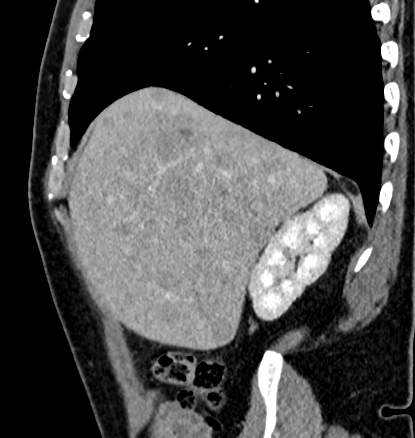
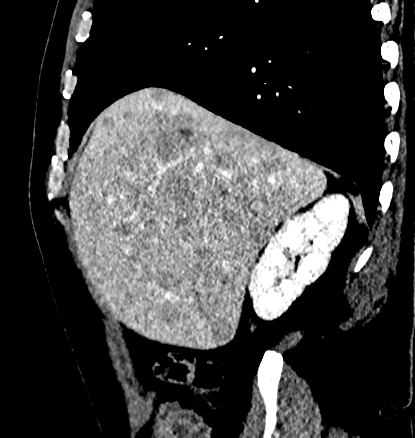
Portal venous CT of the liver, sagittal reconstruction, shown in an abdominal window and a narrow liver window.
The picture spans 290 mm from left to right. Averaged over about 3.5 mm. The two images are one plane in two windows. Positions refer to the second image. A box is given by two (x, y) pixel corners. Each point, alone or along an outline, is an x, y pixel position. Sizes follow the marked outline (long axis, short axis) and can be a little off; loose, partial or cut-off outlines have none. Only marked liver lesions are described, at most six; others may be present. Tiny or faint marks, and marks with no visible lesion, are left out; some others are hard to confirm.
This plane shows at least six marked liver lesions. (1) Hypoattenuating mass, 3.6 x 3.1 cm, in the liver, within (156, 114)-(194, 161). (2) Slightly hypoattenuating lesion mainly in the right lobe, at (208, 306). (3) 1.3 x 1.2 cm round hypoattenuating lesion in the right lobe, within (162, 305)-(178, 322). (4) Slightly hypoattenuating lesion, in the right liver lobe, at (169, 276). (5) Hypoattenuating lesion, 0.8 x 0.6 cm, in the liver, within (118, 225)-(127, 234). (6) Hypoattenuating focal lesion, 0.6 cm, in the liver, within (103, 119)-(110, 125). Lesions 5 and 6 are too small to characterize. Lesion 1 is hypoattenuating to the liver parenchyma by about 25 HU (85 versus 110 HU).